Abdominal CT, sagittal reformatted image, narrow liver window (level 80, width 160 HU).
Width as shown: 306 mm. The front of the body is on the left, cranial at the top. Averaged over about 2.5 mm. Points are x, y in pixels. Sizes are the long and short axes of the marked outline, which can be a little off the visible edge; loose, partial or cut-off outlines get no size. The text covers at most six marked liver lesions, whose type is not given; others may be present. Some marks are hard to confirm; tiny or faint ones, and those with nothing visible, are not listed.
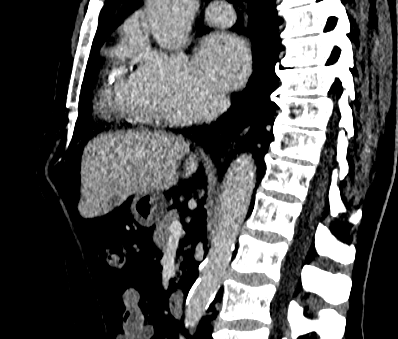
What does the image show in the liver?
A hypoattenuating lesion is seen in the left lobe; it measures about 8 mm on this plane. At this size it is too small to characterize.
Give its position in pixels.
Location on the image: (115, 200).